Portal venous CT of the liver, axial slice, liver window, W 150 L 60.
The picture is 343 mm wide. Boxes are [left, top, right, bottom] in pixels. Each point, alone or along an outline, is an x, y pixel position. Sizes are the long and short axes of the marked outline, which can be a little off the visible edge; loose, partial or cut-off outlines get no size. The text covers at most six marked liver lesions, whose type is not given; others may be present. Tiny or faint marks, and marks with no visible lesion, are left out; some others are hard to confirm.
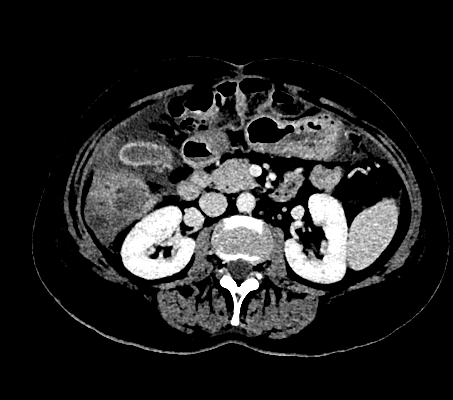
{"findings": "A hypoattenuating mass lesion is seen in the right liver lobe, subcapsular. This slice passes near its lower end.", "appearance": "It measures about 40 HU against about 60 HU in the liver around it.", "position": "It lies at (107, 215).", "impression": "Hypoattenuating mass lesion in the right liver lobe on this slice."}